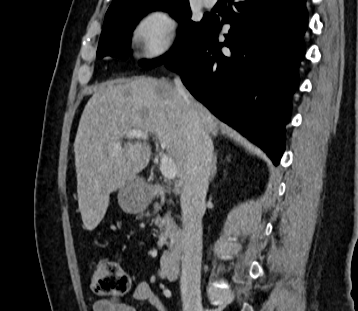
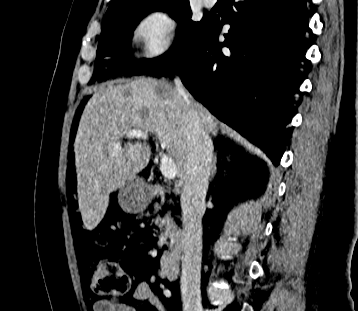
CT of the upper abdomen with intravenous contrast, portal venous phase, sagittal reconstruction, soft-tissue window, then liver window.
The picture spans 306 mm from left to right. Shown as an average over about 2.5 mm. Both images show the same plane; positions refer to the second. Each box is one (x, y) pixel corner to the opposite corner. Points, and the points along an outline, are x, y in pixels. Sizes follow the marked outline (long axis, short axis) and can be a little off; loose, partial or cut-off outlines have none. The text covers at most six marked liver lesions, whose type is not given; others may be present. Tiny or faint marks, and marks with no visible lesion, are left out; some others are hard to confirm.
- Findings: Three marked liver lesions are seen on this plane. (1) Rounded hypoattenuating lesion, 1.9 x 1.6 cm, in the liver, within (154, 81) to (175, 98). (2) 1.0 x 1.0 cm round hypoattenuating, poorly enhancing focal lesion in the liver, within (138, 108) to (148, 118). (3) Hypoattenuating lesion, 0.8 cm, in the left liver lobe, within (123, 89) to (130, 96). Lesion 3 is too small to characterize.
- Appearance: Lesion 1's attenuation is about 60 HU; the adjacent liver is about 85 HU.
- Impression: Three liver lesions, the largest 1.9 cm on this plane. All are hypoattenuating to the liver.